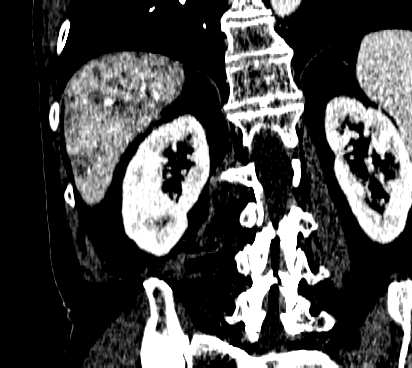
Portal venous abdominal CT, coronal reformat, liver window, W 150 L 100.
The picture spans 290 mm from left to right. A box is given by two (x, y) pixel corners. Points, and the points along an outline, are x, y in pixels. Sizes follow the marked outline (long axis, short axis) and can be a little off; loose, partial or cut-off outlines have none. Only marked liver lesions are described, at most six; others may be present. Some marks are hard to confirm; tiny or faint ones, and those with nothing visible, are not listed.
Findings: Two focal liver lesions are marked on this plane. (1) Hypoattenuating focal lesion, in the right lobe, subcapsular, at (85, 159). (2) Hypoattenuating lesion in the right lobe, at (95, 77). Lesion 1 measures about 90 HU against about 120 HU in the liver around it. It shows heterogeneous contrast enhancement, from about 55 to 130 HU.
Summary: Two liver lesions in the right lobe on this plane.